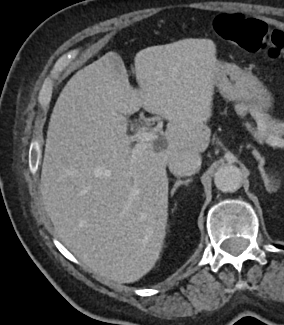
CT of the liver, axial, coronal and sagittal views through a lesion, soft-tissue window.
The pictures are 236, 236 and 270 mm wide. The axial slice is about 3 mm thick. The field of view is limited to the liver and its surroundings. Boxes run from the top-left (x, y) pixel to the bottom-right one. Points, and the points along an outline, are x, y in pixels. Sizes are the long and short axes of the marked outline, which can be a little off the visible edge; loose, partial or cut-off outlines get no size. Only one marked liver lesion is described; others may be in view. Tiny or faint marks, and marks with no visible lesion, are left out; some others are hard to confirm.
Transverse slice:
This slice shows a hypoattenuating lesion in the liver, about 1.4 x 1.1 cm. It is hypoattenuating to the liver parenchyma by about 75 HU (10 versus 85 HU). Its margin is well defined. Location on the image: (152, 138) to (167, 152).
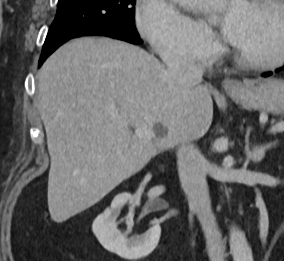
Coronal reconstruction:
1.4 x 1.1 cm. It lies within (152, 122) to (167, 136).
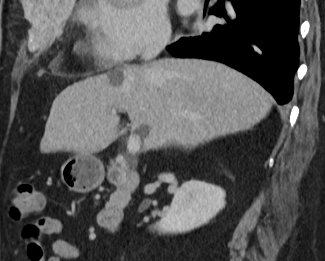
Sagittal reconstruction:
1.1 x 1.0 cm. Position: (138, 124) to (150, 136).
IMPRESSION: The lesion spans 13 mm transverse, 12 mm anteroposterior and 13 mm craniocaudal, volume about 0.96 mL.